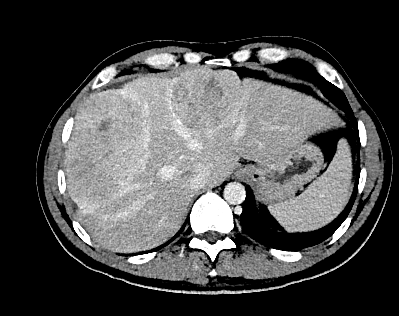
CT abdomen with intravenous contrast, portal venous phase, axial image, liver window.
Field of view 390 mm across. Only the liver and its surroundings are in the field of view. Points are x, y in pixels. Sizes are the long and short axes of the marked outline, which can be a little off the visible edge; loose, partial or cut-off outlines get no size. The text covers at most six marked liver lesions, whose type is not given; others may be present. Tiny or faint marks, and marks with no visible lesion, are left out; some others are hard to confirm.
This slice shows at least two marked liver lesions. (1) Oval nearly isoattenuating mass lesion, 118 x 78 mm, mainly in the right lobe, at (108, 147). (2) 71 x 58 mm faintly hypoattenuating mass lesion mainly in the left lobe, at (202, 101).